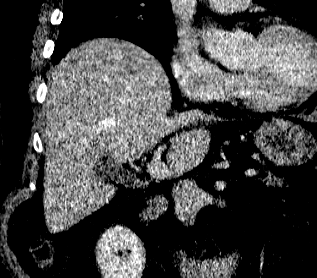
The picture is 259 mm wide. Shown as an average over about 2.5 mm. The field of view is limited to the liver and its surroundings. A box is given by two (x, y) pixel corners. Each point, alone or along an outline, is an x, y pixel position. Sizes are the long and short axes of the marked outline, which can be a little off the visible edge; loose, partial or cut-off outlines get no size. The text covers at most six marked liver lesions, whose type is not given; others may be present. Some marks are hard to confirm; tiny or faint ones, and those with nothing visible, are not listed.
CT of the liver, coronal reformatted image, narrow liver window (level 80, width 180 HU).
Findings: A hypoattenuating lesion is seen in the liver, abutting the liver capsule. It lies at (171, 113).
IMPRESSION: Hypoattenuating lesion in the liver.